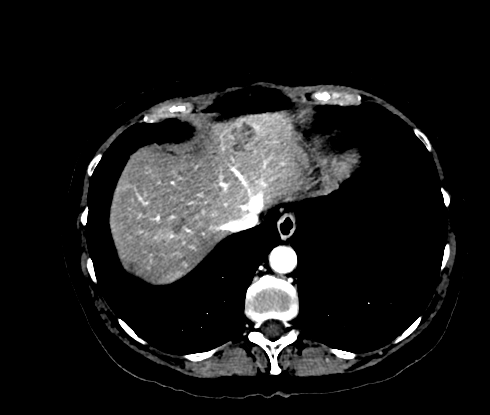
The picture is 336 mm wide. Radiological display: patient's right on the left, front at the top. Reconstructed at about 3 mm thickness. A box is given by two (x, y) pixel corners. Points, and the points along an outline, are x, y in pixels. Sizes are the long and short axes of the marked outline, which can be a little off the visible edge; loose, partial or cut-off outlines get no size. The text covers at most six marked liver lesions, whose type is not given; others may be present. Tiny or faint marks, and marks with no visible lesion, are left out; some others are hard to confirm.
CT abdomen, axial image, liver window, W 160 L 80.
{"findings": "This slice shows a hypoattenuating lesion in the left lobe, about 1.9 x 1.2 cm.", "appearance": "It measures about 80 HU against about 100 HU in the liver around it.", "position": "(232, 124)-(254, 148).", "impression": "Hypoattenuating lesion, 1.9 cm, in the left lobe."}